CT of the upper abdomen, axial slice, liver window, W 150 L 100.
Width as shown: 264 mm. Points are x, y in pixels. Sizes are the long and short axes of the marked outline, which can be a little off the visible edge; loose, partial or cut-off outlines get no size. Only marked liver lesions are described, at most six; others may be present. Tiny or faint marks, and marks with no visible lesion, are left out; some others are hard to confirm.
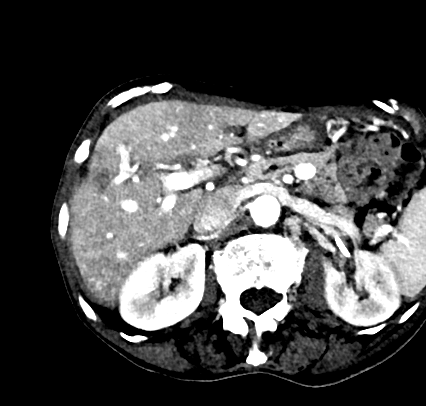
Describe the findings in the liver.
A hypoattenuating focal lesion is seen in the liver; it measures about 14 x 12 mm on this slice.
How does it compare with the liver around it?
Its attenuation is about 85 HU; the adjacent liver is about 120 HU.
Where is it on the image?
Position: (102, 179).